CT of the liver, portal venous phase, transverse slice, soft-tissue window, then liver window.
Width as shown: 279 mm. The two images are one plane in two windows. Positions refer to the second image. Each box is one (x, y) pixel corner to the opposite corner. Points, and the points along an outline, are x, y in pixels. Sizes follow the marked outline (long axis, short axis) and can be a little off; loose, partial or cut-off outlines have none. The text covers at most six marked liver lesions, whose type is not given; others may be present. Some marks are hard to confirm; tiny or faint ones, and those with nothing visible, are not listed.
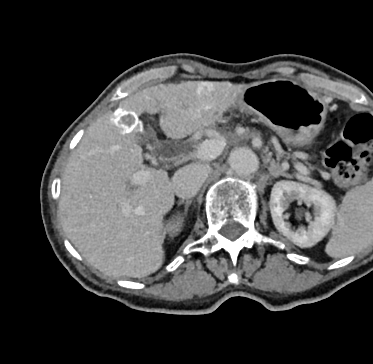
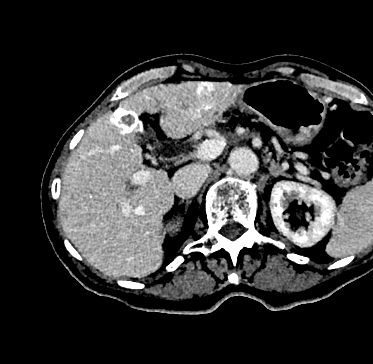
FINDINGS: Two marked liver lesions are seen on this slice. (1) Hypoattenuating lesion, in the right liver lobe, toward the front, at (122, 118). (2) Hyperattenuating lesion in the left liver lobe, at (204, 86). This slice passes near its lower end.
Impression: Multiple liver lesions in both lobes.